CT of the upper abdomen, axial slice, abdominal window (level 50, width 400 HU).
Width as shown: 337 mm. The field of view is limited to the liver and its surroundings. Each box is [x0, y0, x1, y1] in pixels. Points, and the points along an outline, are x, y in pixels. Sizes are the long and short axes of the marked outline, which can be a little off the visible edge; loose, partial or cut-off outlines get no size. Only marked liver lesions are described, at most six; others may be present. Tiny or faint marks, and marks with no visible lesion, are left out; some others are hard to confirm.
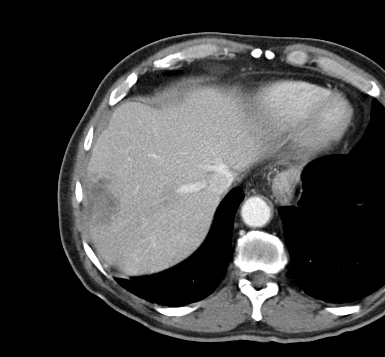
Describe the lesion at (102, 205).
Hypoattenuating lesion in the right liver lobe. This slice passes near its upper end. It measures about 55 HU against about 105 HU in the liver around it.
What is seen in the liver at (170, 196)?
Hypoattenuating lesion in the right liver lobe. It is larger on the slices above. It is hypoattenuating to the liver parenchyma by about 20 HU (95 versus 115 HU).